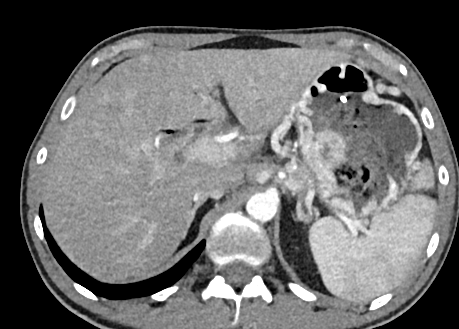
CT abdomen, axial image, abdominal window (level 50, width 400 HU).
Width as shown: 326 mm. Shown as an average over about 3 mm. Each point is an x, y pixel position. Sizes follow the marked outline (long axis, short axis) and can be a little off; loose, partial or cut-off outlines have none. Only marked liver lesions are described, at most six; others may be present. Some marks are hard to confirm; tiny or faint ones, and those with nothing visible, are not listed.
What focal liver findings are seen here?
This slice shows a hypoattenuating lesion in the right hepatic lobe, anteriorly.
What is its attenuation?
Its attenuation is about 75 HU; the adjacent liver is about 95 HU.
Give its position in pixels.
Position: (114, 107).